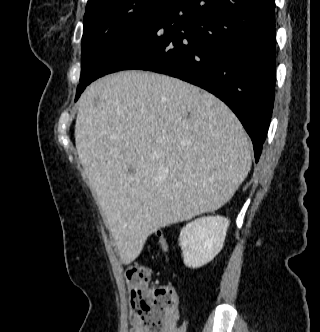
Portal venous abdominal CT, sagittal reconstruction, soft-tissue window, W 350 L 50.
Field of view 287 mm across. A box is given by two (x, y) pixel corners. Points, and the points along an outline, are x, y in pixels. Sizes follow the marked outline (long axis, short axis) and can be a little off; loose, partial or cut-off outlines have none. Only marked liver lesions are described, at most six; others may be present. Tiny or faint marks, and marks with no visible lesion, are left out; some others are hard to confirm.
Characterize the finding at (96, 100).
Hypoattenuating lesion in the liver. Only its margin lies in this plane.
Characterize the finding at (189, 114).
Hypoattenuating, poorly enhancing focal lesion in the right lobe. Its attenuation is about 55 HU; the adjacent liver is about 90 HU.
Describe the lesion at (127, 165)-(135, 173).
Hypoattenuating focal lesion in the right hepatic lobe, about 9 mm. At this size it is too small to characterize.